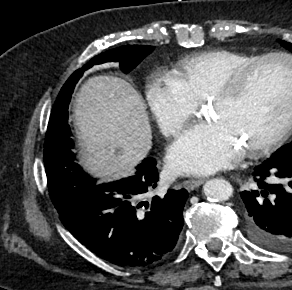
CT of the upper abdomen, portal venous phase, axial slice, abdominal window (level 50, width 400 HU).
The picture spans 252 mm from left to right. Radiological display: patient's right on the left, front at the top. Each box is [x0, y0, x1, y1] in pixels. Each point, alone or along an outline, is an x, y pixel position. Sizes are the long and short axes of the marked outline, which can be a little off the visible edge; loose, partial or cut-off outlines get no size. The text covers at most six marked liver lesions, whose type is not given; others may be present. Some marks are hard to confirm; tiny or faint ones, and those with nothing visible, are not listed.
On this image: Hypoattenuating focal lesion in the right liver lobe, about 9 mm. At this size it is too small to characterize. Position: [114, 147, 123, 155].
Summary: Hypoattenuating focal lesion in the right liver lobe, 9 mm on this slice.